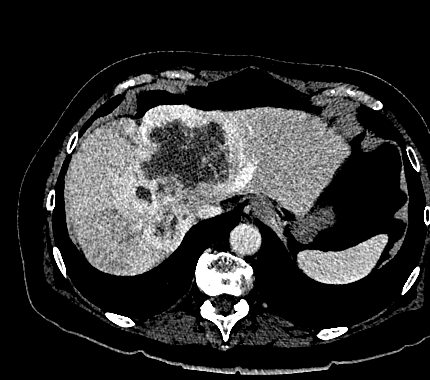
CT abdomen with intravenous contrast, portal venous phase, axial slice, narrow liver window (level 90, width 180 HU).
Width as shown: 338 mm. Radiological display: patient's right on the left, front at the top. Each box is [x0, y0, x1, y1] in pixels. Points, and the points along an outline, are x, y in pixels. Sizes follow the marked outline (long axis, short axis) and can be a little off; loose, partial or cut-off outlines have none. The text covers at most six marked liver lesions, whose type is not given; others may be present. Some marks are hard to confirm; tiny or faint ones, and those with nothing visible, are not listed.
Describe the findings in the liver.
There is a heterogeneously enhancing mass lesion in the liver, subcapsular, measuring about 111 by 89 mm.
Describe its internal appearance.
It enhances only in part, measuring from about 25 to 150 HU.
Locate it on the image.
Location on the image: [124, 106, 240, 246].